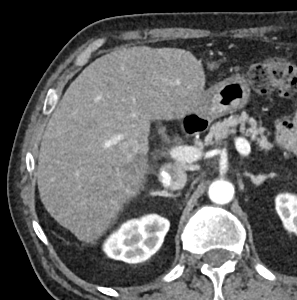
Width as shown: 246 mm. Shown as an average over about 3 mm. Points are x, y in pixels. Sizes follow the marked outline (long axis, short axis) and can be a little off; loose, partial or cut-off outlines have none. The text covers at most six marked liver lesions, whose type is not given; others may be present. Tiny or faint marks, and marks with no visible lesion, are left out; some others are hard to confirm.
CT abdomen, axial slice, soft-tissue window, W 400 L 40.
- Findings: This slice shows a hypoattenuating lesion in the right hepatic lobe. This slice passes near its lower end.
- Appearance: It measures about 50 HU against about 75 HU in the liver around it.
- Position: (131, 169).
- Impression: Hypoattenuating lesion in the right hepatic lobe on this slice.